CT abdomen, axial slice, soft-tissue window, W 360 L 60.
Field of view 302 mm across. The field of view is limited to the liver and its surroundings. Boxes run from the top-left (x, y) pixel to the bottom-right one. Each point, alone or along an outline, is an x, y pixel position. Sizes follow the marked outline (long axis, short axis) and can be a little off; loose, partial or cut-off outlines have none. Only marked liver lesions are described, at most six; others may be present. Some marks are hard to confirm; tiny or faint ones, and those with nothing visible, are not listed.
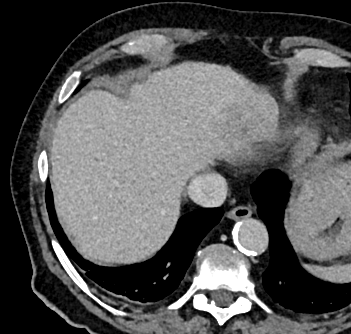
A hypoattenuating mass lesion is seen in the left lobe. It is hypoattenuating to the liver parenchyma by about 20 HU (85 versus 105 HU). Position: (244, 126).